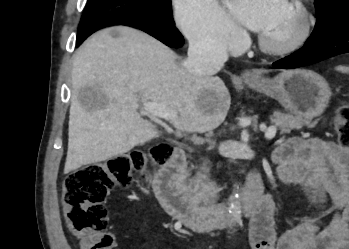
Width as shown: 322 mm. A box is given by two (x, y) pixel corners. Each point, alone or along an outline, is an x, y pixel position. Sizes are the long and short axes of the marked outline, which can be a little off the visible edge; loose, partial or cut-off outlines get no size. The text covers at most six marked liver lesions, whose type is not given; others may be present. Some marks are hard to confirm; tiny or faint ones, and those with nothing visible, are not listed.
CT of the upper abdomen, portal venous phase, coronal reformatted image, soft-tissue window.
Findings: Four marked liver lesions are seen on this plane. (1) Poorly enhancing, hypoattenuating lesion, 30 x 26 mm, in the liver, outline (204, 88) (212, 88) (222, 92) (226, 99) (224, 110) (215, 114) (204, 114) (198, 110) (195, 103) (195, 98) (198, 92). (2) Poorly enhancing, hypoattenuating mass, in the right hepatic lobe, at (91, 98). Only its margin lies in this plane. (3) 9 mm hypoattenuating focal lesion in the right liver lobe, outline (112, 30) (117, 30) (119, 32) (119, 36) (117, 37) (111, 36) (110, 33). (4) Hypoattenuating focal lesion in the liver, at (176, 60). Lesion 1's attenuation is about 55 HU; the adjacent liver is about 100 HU.
Conclusion: Multiple liver lesions. All are hypoattenuating to the liver.